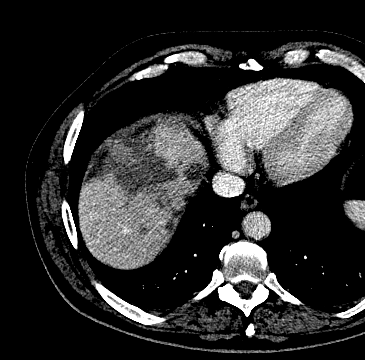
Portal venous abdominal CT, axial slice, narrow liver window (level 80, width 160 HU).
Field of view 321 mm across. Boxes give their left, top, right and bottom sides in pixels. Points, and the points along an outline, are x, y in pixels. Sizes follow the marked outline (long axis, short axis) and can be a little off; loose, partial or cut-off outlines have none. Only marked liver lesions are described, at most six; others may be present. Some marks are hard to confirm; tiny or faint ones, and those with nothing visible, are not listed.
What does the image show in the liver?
This slice shows at least four marked liver lesions. (1) Large lobulated hypoattenuating, poorly enhancing mass mostly in the right hepatic lobe, at (134, 165). (2) Hypoattenuating lesion, 1.9 x 1.6 cm, in the liver, within left=183, top=163, right=203, bottom=180. (3) Hypoattenuating focal lesion in the right hepatic lobe, posteriorly, at (142, 229). It is larger on the slices above. (4) Hypoattenuating lesion in the right liver lobe, at (169, 226).
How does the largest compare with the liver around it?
Lesion 1 is hypoattenuating to the liver parenchyma by about 45 HU (45 versus 90 HU). Its outline is notched, as when neighboring lesions touch.